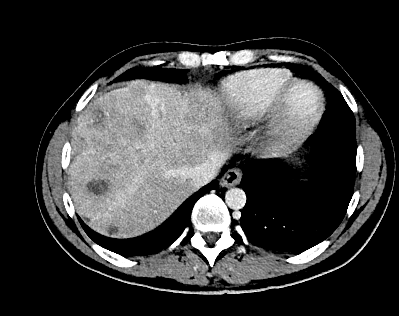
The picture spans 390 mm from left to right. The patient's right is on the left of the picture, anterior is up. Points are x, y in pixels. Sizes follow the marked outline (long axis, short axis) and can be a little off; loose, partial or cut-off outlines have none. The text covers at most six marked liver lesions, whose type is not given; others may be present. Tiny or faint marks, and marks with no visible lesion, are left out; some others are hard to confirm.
CT of the upper abdomen, portal venous phase, axial slice, liver window.
This slice shows at least two marked liver lesions. (1) Large nearly isoattenuating mass, mainly in the right lobe, at (113, 141). (2) 11 by 10 mm rounded hypoattenuating lesion in the right liver lobe, at (112, 230). Lesion 1's attenuation is about 80 HU; the adjacent liver is about 85 HU.